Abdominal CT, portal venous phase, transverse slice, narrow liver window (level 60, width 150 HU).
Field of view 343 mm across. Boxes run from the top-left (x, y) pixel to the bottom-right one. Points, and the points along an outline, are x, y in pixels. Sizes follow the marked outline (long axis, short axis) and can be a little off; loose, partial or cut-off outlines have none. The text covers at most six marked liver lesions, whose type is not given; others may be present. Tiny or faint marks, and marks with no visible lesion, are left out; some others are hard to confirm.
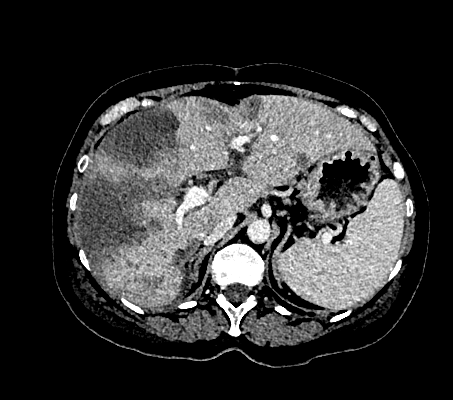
Description: This slice shows six marked areas, which belong to five liver lesions. (1a) Large lobulated poorly enhancing, hypoattenuating part mostly in the right hepatic lobe, at (112, 215). (2) Ovoid hypoattenuating, poorly enhancing focal lesion, 21 x 16 mm, in the left lobe, abutting the liver capsule, outline 251,97 259,97 262,103 262,108 256,119 243,119 240,116 240,109 243,102. (1b) Poorly enhancing, hypoattenuating part, in the liver, at (181, 256). (3) Rounded poorly enhancing, hypoattenuating focal lesion, in the left liver lobe, at (302, 162). This slice passes near its lower end. (4) Hypoattenuating focal lesion, in the left lobe, at (219, 116). (5) Hypoattenuating lesion in the right liver lobe, toward the back, at (151, 284). Part 1a's attenuation is about 35 HU; the adjacent liver is about 75 HU. It could be a cluster of lesions or two adjacent lesions that have merged.
Summary: Multiple liver lesions in both lobes. All are hypoattenuating to the liver.